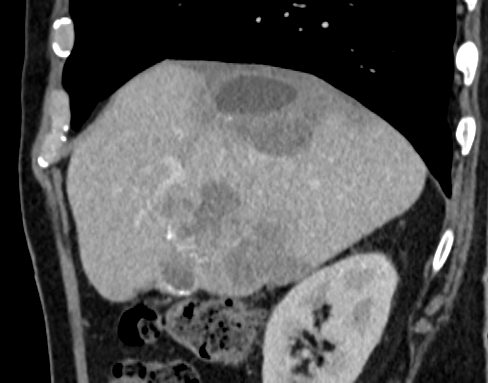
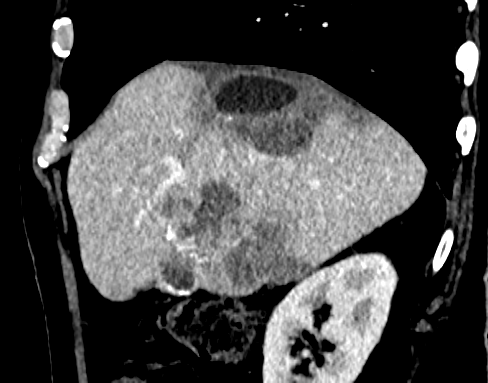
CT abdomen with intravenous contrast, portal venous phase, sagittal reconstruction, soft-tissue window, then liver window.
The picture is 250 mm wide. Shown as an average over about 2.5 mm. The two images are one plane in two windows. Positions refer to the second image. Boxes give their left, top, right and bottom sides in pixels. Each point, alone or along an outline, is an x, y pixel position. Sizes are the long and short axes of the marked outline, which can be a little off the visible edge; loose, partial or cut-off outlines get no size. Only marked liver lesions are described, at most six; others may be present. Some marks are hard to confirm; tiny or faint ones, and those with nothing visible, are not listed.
Two marked liver lesions are seen on this plane. (1) Large lobulated hypoattenuating lesion in the right liver lobe, subcapsular, at (210, 244). (2) 92 by 45 mm hypoattenuating lesion in the right hepatic lobe, outline (210, 63) (259, 64) (302, 72) (346, 102) (363, 109) (370, 118) (365, 124) (349, 124) (338, 114) (329, 114) (313, 127) (311, 140) (303, 151) (289, 157) (263, 153) (245, 140) (228, 138) (216, 128) (194, 120) (192, 94) (201, 70). Lesion 1 is hypoattenuating to the liver parenchyma by about 30 HU (75 versus 105 HU). It shows heterogeneous contrast enhancement, from about 50 to 110 HU. Its outline is notched, as when neighboring lesions touch.